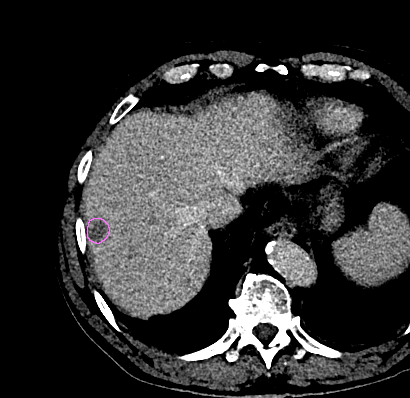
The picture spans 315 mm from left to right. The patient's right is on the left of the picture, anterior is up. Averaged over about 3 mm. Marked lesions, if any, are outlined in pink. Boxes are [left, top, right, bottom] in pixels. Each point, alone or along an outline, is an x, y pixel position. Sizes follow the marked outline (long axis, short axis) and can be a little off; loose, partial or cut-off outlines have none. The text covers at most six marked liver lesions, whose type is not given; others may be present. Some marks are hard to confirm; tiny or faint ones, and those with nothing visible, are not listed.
CT abdomen, axial slice, narrow liver window (level 80, width 160 HU).
- Findings: Hypoattenuating focal lesion in the right hepatic lobe, about 18 x 16 mm.
- Appearance: Its attenuation is about 55 HU; the adjacent liver is about 85 HU.
- Impression: Hypoattenuating focal lesion in the right hepatic lobe, up to 1.8 cm here.